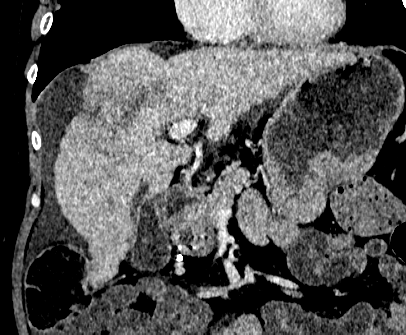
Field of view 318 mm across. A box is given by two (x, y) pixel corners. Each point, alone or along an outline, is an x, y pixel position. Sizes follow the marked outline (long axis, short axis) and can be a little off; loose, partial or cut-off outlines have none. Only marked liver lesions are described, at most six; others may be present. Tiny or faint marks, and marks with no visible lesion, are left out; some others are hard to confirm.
CT of the liver, portal venous phase, coronal reformat, narrow liver window (level 50, width 160 HU).
Findings: Large lobulated hypoattenuating lesion in the liver. It is hypoattenuating to the liver parenchyma by about 20 HU (55 versus 75 HU). It may consist of adjoining lesions. Location on the image: (106, 110).
Summary: Large lobulated hypoattenuating lesion in the liver.